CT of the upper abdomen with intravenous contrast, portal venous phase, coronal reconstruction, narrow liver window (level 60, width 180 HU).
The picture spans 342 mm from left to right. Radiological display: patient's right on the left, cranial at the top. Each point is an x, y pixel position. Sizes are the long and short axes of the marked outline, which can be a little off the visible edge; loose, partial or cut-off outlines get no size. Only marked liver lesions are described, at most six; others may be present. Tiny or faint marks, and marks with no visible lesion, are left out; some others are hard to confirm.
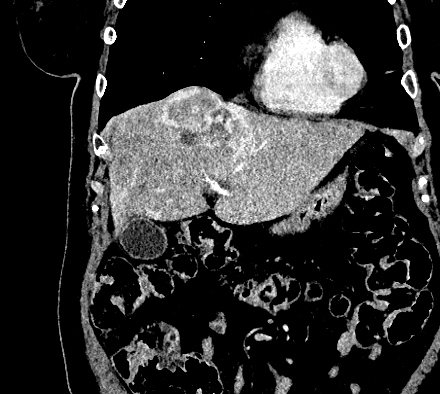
- Findings: Large lesion with heterogeneous enhancement in the liver.
- Appearance: Its values run from about 40 to 125 HU. Its outline is notched, as when neighboring lesions touch.
- Position: It lies at (193, 115).
- Impression: Large lesion with heterogeneous enhancement in the liver.